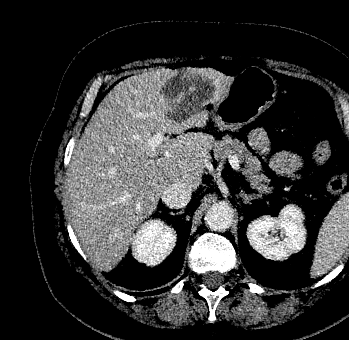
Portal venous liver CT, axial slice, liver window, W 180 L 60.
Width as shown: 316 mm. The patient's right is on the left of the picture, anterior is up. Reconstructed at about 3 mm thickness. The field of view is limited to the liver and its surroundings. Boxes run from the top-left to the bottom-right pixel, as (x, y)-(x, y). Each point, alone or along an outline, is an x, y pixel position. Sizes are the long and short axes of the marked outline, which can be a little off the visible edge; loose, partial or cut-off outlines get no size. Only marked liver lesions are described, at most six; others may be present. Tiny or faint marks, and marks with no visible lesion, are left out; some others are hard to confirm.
This slice shows a hypoattenuating lesion in the left lobe, about 5.2 x 4.2 cm. Its attenuation is about 30 HU; the adjacent liver is about 75 HU. It lies within (161, 69)-(214, 122).